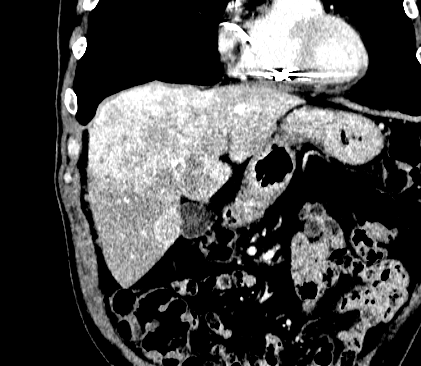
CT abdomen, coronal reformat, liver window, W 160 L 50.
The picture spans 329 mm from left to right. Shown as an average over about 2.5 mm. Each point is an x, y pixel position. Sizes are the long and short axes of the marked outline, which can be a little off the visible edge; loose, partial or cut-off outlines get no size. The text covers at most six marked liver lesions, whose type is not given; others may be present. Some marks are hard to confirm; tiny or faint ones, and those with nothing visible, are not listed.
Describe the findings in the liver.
At least three marked liver lesions are seen on this plane. (1) Large lesion in the liver, at (156, 140). (2) Faintly hyperattenuating focal lesion, 26 x 21 mm, in the liver, abutting the liver capsule, at (166, 226). (3) Focal lesion in the right liver lobe, at (117, 110).